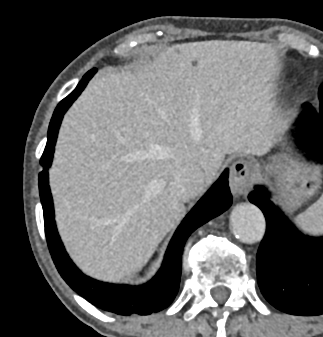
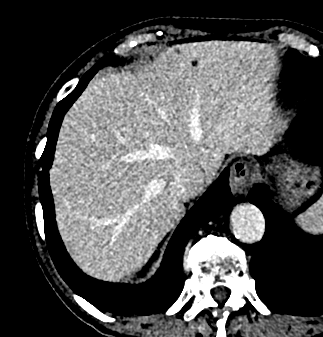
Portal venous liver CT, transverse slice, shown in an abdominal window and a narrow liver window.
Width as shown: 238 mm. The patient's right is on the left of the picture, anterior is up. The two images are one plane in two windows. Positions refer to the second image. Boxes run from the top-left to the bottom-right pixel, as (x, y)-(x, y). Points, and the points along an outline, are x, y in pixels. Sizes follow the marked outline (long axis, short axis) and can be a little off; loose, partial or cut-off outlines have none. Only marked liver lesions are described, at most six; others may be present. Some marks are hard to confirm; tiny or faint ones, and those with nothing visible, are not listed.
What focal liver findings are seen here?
A hypoattenuating focal lesion is seen in the left lobe; it measures about 0.6 cm on this slice. At this size it is too small to characterize.
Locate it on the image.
It lies within (191, 59)-(197, 66).